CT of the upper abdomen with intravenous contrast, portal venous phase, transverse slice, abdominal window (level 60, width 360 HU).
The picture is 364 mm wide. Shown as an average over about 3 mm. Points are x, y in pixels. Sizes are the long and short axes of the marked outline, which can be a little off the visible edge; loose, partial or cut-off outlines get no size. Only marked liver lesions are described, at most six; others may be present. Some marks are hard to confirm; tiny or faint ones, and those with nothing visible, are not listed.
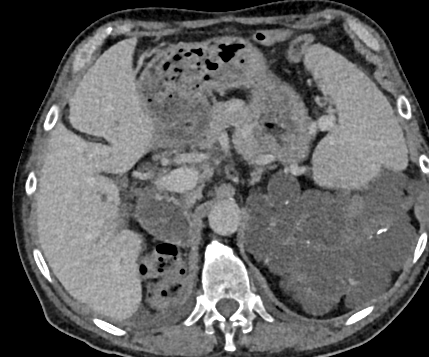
This slice shows a hypoattenuating focal lesion in the right lobe, about 7 mm. At this size it is too small to characterize. Position: (103, 197).